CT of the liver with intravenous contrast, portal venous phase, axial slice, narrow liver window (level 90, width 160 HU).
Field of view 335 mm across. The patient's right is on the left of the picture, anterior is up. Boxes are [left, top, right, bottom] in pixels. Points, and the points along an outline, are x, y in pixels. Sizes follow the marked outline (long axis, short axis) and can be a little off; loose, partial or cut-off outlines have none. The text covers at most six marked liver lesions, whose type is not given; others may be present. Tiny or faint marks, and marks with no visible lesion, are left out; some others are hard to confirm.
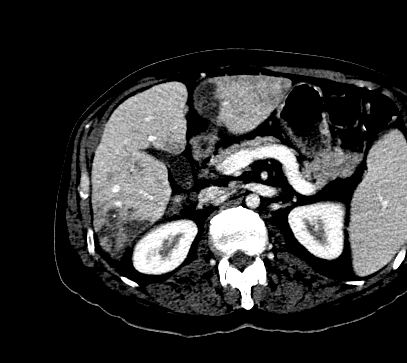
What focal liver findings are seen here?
Four focal liver lesions are marked on this slice. (1) Hypoattenuating, poorly enhancing lesion in the right liver lobe, subcapsular, at (116, 231). This slice passes near its lower end. (2) 33 by 20 mm ovoid poorly enhancing, hypoattenuating lesion mostly in the left hepatic lobe, abutting the liver capsule, within [196, 82, 220, 120]. (3) Hypoattenuating focal lesion in the liver, at (172, 146). (4) Hypoattenuating focal lesion, 5 mm, in the right lobe, within [128, 208, 133, 213]. Lesion 4 is too small to characterize.
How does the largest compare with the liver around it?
Lesion 1 measures about 60 HU against about 105 HU in the liver around it.